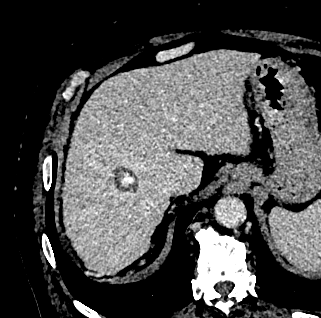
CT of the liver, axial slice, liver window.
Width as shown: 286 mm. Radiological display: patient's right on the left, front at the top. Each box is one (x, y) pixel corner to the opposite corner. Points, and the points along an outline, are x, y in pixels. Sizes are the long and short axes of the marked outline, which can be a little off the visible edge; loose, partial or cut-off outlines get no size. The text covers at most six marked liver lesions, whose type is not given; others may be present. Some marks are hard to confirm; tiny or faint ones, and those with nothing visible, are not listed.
- Findings: This slice shows a heterogeneous lesion in the right hepatic lobe, about 26 by 19 mm.
- Position: Its outline runs through 118,167 122,167 131,171 137,183 137,187 134,191 121,190 116,186 114,181 114,171.
- Impression: Heterogeneous lesion in the right hepatic lobe, 2.6 cm on this slice.